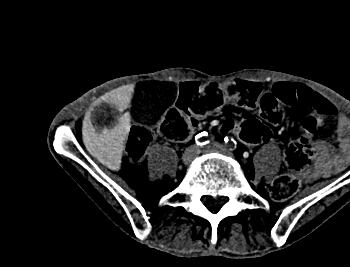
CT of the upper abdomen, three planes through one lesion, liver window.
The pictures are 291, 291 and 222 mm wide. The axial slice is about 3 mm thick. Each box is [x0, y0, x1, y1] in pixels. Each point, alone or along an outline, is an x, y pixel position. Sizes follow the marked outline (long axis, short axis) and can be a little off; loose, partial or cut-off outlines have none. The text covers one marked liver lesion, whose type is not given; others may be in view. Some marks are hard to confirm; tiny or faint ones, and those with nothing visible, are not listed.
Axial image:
There is a hypoattenuating lesion in the right liver lobe, measuring about 2.8 x 2.5 cm. Its attenuation is about 45 HU; the adjacent liver is about 105 HU. Its bounding box is [90, 101, 120, 132].
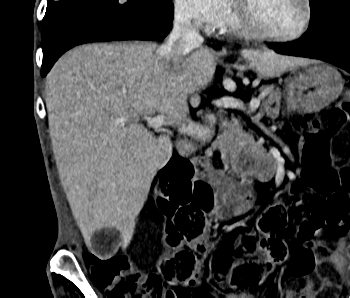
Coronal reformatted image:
2.7 x 2.3 cm. It lies within [90, 226, 121, 256].
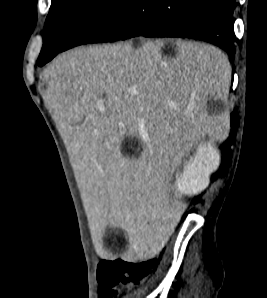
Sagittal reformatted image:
2.7 x 2.3 cm. Position: [102, 226, 129, 256].
Summary: The lesion spans 27 mm transverse, 27 mm anteroposterior and 26 mm craniocaudal, volume about 8.5 mL.